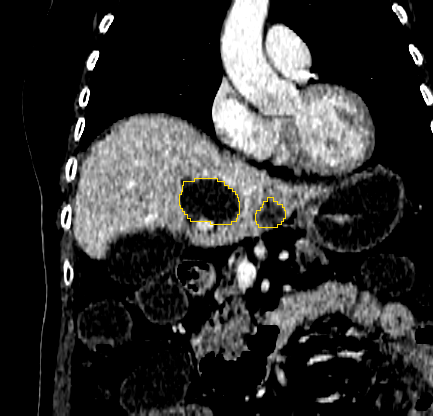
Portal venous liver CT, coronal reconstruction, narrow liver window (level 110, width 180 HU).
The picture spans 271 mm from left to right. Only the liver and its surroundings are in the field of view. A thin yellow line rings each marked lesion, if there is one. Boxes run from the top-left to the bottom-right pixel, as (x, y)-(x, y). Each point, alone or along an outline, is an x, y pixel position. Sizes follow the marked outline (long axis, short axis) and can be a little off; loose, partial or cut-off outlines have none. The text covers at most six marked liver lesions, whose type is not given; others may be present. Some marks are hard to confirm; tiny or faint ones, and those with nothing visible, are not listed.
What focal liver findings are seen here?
This plane shows two marked liver lesions. (1) Ovoid hypoattenuating mass lesion, 40 x 30 mm, in the liver, at (205, 199). (2) 19 x 16 mm poorly enhancing, hypoattenuating lesion in the liver, at (271, 214).
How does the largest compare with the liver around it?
Lesion 1 is hypoattenuating to the liver parenchyma by about 100 HU (25 versus 125 HU). It is well defined.